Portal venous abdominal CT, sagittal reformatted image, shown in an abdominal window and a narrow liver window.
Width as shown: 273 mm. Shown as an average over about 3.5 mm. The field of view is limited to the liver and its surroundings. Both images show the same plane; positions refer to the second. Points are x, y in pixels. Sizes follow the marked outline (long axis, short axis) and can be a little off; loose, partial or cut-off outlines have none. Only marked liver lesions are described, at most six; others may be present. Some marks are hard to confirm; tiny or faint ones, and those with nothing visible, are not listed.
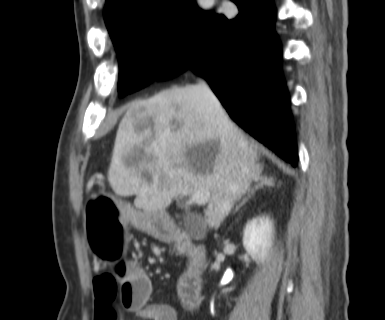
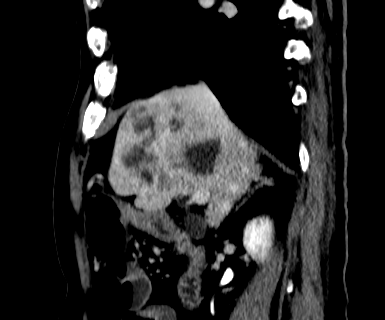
FINDINGS: A large hypoattenuating mass is seen in the liver. It measures about 90 HU against about 110 HU in the liver around it. It is partially enhancing, ranging from about 20 to 120 HU. Location on the image: (174, 144).
Summary: Large hypoattenuating mass in the liver.